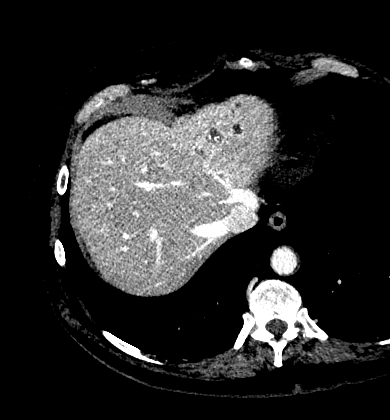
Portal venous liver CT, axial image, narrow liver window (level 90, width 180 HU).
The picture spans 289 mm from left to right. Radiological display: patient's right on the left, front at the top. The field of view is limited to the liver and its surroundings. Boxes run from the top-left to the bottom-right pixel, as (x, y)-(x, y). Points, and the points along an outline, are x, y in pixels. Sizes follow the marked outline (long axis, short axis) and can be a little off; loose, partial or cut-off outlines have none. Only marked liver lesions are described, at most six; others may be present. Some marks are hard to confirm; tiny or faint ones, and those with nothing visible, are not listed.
- Findings: This slice shows a hypoattenuating lesion in the liver, about 10 x 8 mm.
- Appearance: It measures about 65 HU against about 120 HU in the liver around it. It is well defined.
- Position: Its outline runs through (212, 129) (216, 129) (220, 133) (220, 140) (215, 141) (212, 139) (210, 135) (210, 131).
- Impression: Hypoattenuating lesion in the liver, up to 1.0 cm here.